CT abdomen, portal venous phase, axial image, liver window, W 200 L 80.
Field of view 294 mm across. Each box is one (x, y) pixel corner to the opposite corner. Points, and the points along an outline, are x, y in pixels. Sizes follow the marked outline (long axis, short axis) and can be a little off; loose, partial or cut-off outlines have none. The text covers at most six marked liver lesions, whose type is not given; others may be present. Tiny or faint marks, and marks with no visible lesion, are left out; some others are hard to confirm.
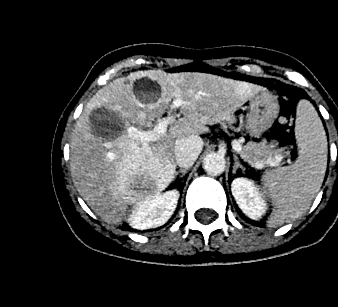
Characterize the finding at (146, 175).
Mass with heterogeneous contrast enhancement mostly in the right hepatic lobe. Its values run from about 80 to 145 HU.
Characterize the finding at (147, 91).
Hypoattenuating lesion in the liver, about 26 x 22 mm. It measures about 30 HU against about 105 HU in the liver around it. It is well defined.
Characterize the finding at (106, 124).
Hypoattenuating, poorly enhancing mass in the right lobe, about 34 x 27 mm. Its attenuation is about 45 HU; the adjacent liver is about 105 HU. It is well circumscribed.